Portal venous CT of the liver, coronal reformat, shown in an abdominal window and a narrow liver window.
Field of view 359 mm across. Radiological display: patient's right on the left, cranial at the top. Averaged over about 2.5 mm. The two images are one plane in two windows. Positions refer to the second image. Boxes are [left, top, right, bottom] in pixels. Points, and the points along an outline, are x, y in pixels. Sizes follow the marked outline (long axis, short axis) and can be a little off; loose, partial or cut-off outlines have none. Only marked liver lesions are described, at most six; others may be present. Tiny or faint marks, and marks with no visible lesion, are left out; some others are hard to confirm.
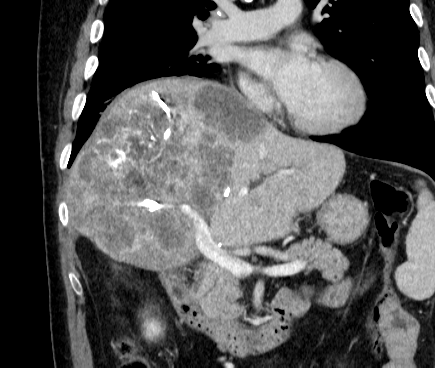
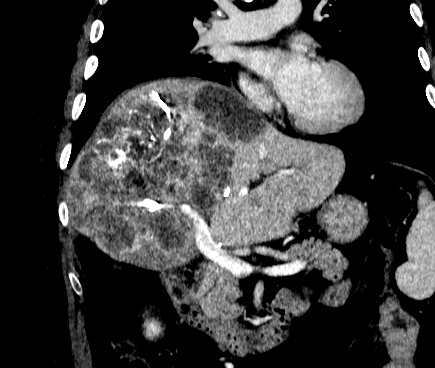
On this image: Large hypoattenuating mass lesion mostly in the right hepatic lobe, subcapsular. It measures about 75 HU against about 115 HU in the liver around it. Its attenuation is heterogeneous, from about 35 to 145 HU. A markedly hyperattenuating focus of over 1000 HU lies within it at (151, 204). Position: (153, 137).
Conclusion: Large hypoattenuating mass lesion mostly in the right hepatic lobe on this plane.